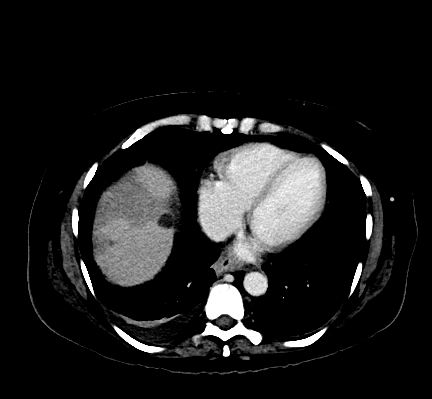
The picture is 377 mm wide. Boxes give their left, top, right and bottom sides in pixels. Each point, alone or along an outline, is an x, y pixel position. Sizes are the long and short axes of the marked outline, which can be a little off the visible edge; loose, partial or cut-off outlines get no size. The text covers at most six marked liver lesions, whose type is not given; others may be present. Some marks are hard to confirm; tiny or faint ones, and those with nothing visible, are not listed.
CT of the liver, portal venous phase, axial slice, liver window.
Round hypoattenuating focal lesion in the liver, about 14 x 13 mm. It measures about 10 HU against about 75 HU in the liver around it. It is well defined. Its edge follows (165, 213) (170, 214) (173, 218) (172, 224) (168, 227) (161, 226) (158, 223) (158, 219) (160, 216).